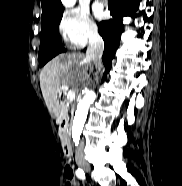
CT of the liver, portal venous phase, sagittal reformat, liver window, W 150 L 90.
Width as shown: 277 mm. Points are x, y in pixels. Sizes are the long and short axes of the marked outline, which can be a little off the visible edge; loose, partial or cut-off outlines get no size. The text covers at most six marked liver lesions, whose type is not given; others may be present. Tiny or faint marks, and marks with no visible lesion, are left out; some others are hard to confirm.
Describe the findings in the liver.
This plane shows a lobulated hypoattenuating mass lesion mostly in the left hepatic lobe.
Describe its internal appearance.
It measures about 90 HU against about 110 HU in the liver around it. It may consist of adjoining lesions.
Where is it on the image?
Position: (72, 75).